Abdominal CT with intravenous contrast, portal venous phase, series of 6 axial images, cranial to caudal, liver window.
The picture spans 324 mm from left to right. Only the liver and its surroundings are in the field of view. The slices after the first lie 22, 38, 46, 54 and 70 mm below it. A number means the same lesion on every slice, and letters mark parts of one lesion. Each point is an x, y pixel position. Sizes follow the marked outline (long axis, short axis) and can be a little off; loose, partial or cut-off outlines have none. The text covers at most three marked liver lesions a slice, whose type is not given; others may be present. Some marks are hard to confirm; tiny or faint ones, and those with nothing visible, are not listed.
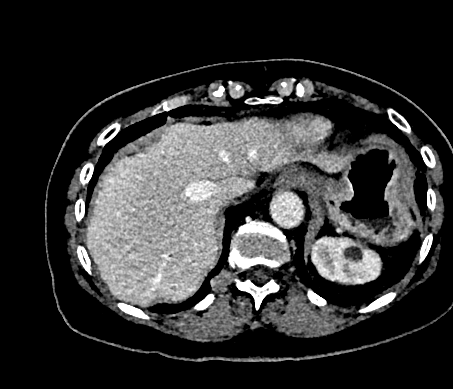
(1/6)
No marked lesion here.
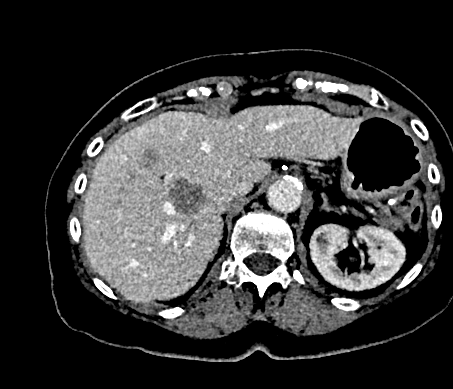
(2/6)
Two marked liver lesions are seen on this slice. (1) 28 x 24 mm rounded hypoattenuating lesion in the right liver lobe, at (188, 198). (2) Hypoattenuating focal lesion, in the right lobe, at (151, 157). It is larger on the slices below. Lesion 1 is hypoattenuating to the liver parenchyma by about 45 HU (60 versus 105 HU).
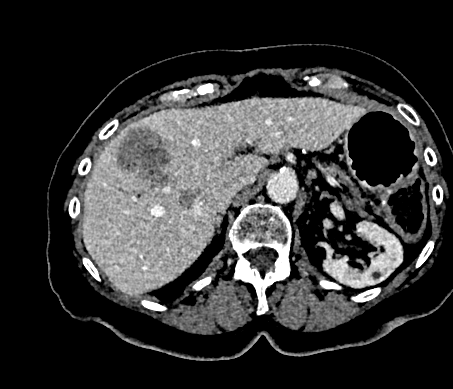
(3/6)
This slice shows two marked liver lesions. (2) Hypoattenuating mass, 46 x 37 mm, in the right hepatic lobe, at (141, 151). (1) Hypoattenuating lesion in the right liver lobe, at (188, 197). This slice passes near its lower end. Lesion 2 measures about 65 HU against about 110 HU in the liver around it.
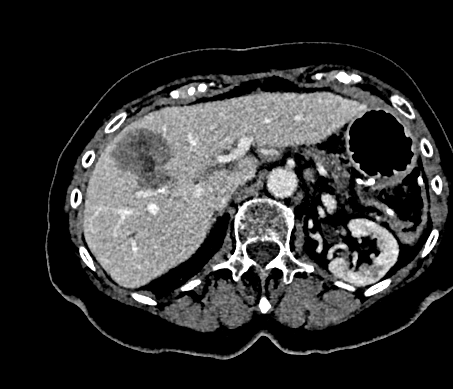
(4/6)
(2) There is a hypoattenuating, poorly enhancing lesion in the right liver lobe, measuring about 48 x 38 mm. Its attenuation is about 60 HU; the adjacent liver is about 105 HU.
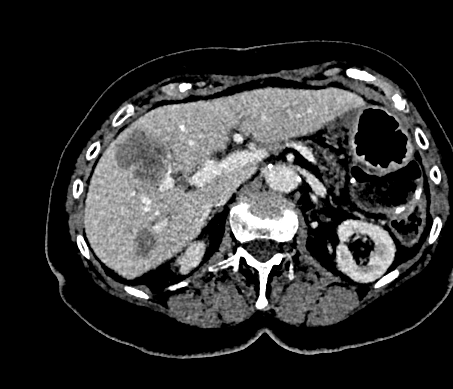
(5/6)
Two focal liver lesions are marked on this slice. (2) Round hypoattenuating mass lesion, 45 x 38 mm, in the right hepatic lobe, at (146, 157). (3) Hypoattenuating lesion, 20 x 16 mm, in the right hepatic lobe, at (145, 241). Lesion 2 is hypoattenuating to the liver parenchyma by about 40 HU (65 versus 105 HU).
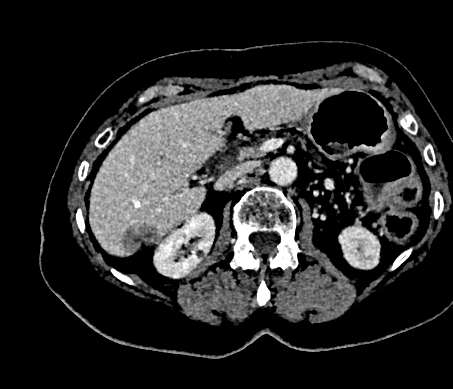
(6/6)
(3) Ovoid hypoattenuating lesion in the right liver lobe, subcapsular, about 27 x 19 mm. It measures about 60 HU against about 105 HU in the liver around it. It enhances only in part, measuring from about 20 to 80 HU.
Impression: These slices show three marked liver lesions in the right lobe.